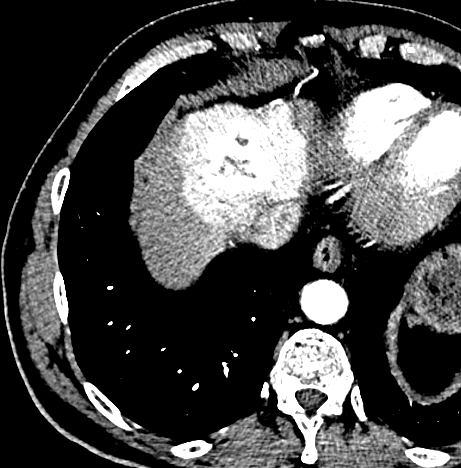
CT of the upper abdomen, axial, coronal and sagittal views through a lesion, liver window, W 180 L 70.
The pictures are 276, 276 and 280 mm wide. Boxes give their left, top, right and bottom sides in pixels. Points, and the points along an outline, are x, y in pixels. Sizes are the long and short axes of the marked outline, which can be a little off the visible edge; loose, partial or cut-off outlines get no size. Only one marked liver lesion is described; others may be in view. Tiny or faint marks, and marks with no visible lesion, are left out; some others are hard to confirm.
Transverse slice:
There is a hyperattenuating mass lesion in the liver, abutting the liver capsule, measuring about 89 by 77 mm. Its attenuation is about 165 HU; the adjacent liver is about 80 HU. Its attenuation is heterogeneous. Its edge follows (278, 98) (293, 108) (295, 128) (305, 142) (305, 180) (301, 189) (289, 199) (267, 203) (243, 220) (224, 227) (213, 227) (194, 217) (179, 197) (181, 170) (177, 163) (177, 146) (190, 118) (200, 110) (216, 106) (236, 106) (247, 113).
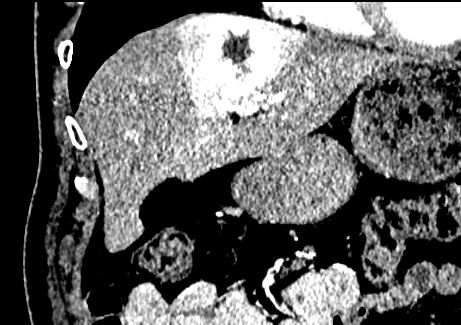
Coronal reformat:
82 by 58 mm. Its edge follows (203, 13) (258, 18) (304, 33) (303, 46) (293, 50) (291, 59) (275, 71) (273, 78) (244, 93) (241, 99) (229, 107) (229, 112) (222, 113) (220, 118) (196, 118) (195, 100) (189, 93) (190, 77) (186, 73) (186, 65) (178, 59) (181, 40) (175, 29) (183, 20).
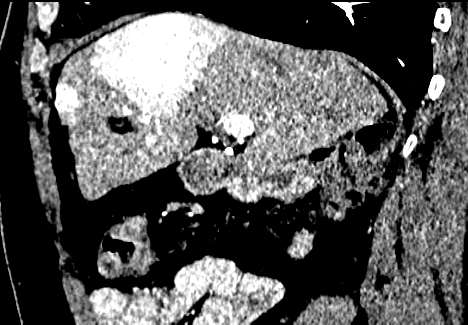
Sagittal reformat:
78 by 63 mm. Outline: (159, 13) (195, 15) (224, 27) (218, 48) (202, 63) (203, 76) (195, 79) (179, 97) (176, 118) (157, 118) (154, 111) (139, 109) (127, 89) (110, 83) (102, 75) (102, 51) (97, 46) (98, 40) (106, 35).
Conclusion: The lesion is 8.1 x 7.9 x 6.3 cm in extent (transverse x anteroposterior x craniocaudal), about 140 mL.